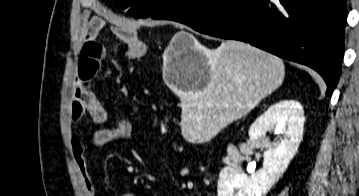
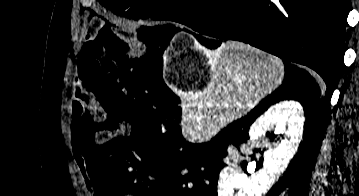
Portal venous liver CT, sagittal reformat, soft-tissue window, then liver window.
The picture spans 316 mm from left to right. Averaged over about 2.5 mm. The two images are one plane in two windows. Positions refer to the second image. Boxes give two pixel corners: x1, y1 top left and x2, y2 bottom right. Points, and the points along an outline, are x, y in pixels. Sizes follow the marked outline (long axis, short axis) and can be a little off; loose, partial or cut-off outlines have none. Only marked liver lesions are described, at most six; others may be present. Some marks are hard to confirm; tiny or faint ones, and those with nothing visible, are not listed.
Description: This plane shows an oval poorly enhancing, hypoattenuating mass in the liver, abutting the liver capsule, about 5.7 x 4.0 cm. It measures about 45 HU against about 125 HU in the liver around it. It lies within x1=165 y1=34 x2=210 y2=95.
IMPRESSION: Oval poorly enhancing, hypoattenuating mass in the liver, up to 5.7 cm here.